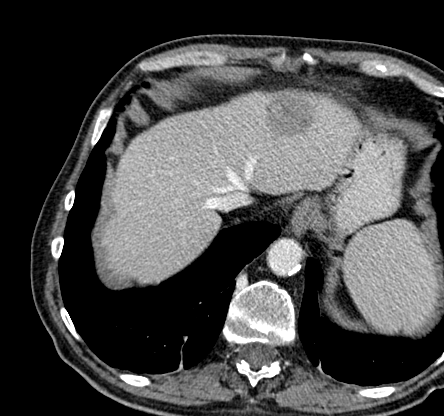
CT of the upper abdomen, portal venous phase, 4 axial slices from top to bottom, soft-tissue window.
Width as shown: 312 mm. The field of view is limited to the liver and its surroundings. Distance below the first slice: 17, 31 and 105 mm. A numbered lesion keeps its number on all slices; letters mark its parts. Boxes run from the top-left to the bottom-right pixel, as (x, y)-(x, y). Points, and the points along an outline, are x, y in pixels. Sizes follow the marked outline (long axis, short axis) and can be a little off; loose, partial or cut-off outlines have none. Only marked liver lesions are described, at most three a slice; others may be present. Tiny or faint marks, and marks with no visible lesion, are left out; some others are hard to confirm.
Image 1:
(1) A round hypoattenuating lesion is seen in the left lobe; it measures about 36 x 32 mm on this slice. It is hypoattenuating to the liver parenchyma by about 40 HU (70 versus 110 HU). Location on the image: (266, 92)-(314, 136).
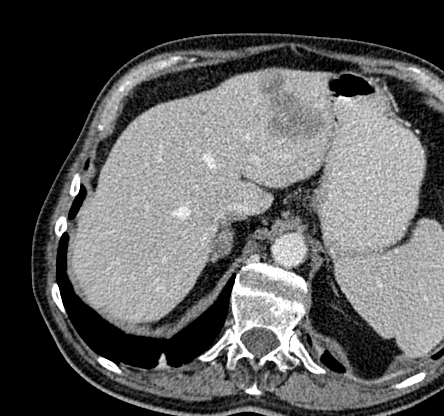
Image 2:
(1) A lobulated hypoattenuating mass lesion is seen in the left liver lobe; it measures about 58 x 34 mm overall on this slice. Its attenuation is about 70 HU; the adjacent liver is about 115 HU. It could be a cluster of lesions or two adjacent lesions that have merged. Its bounding box is (259, 71)-(324, 139).
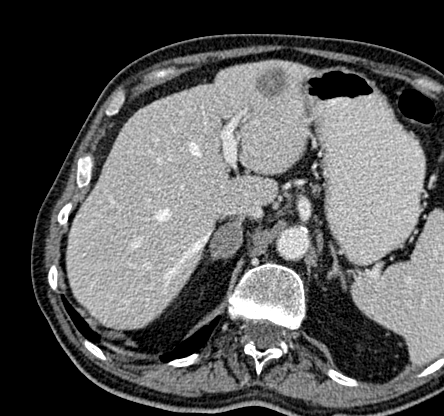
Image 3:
(1) Round poorly enhancing, hypoattenuating lesion in the left hepatic lobe. This slice passes near its lower end. Its attenuation is about 50 HU; the adjacent liver is about 115 HU. Its margin is well defined. Position: (273, 82).
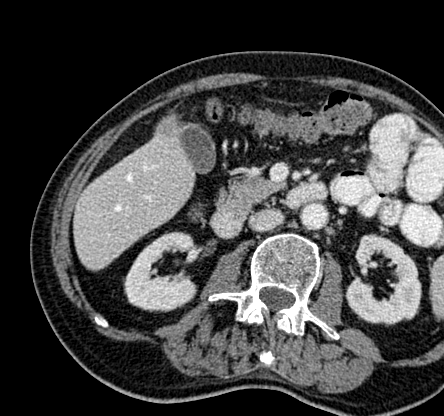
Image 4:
(2) There is a round hypoattenuating lesion in the liver. It is larger on the slices above. Its attenuation is about 75 HU; the adjacent liver is about 115 HU. It lies at (168, 129).
Conclusion: Two marked liver lesions are seen on these slices. The largest has a longest axial diameter of 60 mm over all slices, spans 48 mm from top to bottom and holds about 39 mL.